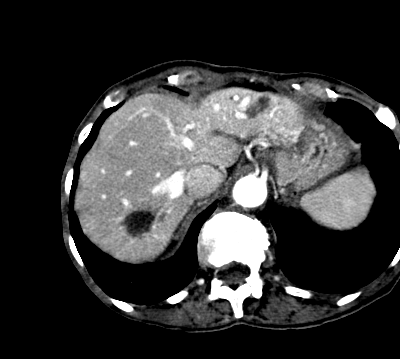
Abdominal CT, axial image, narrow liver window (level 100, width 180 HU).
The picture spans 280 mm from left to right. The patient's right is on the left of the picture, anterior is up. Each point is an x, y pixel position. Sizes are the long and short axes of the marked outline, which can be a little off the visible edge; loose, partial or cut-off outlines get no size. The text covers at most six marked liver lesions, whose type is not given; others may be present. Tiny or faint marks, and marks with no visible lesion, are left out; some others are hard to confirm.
Two focal liver lesions are marked on this slice. (1) Hypoattenuating focal lesion, in the right hepatic lobe, posteriorly, at (139, 222). (2) 2.0 x 1.0 cm hypoattenuating focal lesion in the left lobe, at (261, 104). Lesion 1 measures about 30 HU against about 120 HU in the liver around it.